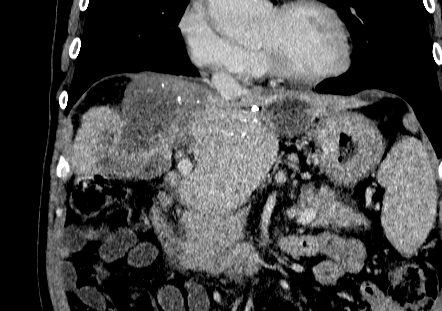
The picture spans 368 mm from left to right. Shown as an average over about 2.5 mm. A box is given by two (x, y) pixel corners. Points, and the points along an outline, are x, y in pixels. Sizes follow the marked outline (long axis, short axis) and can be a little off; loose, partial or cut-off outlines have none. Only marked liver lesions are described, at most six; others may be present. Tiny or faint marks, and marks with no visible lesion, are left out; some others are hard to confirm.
CT of the liver, coronal reformat, narrow liver window (level 60, width 200 HU).
FINDINGS: One marked liver lesion appears as at least two separate parts on this plane. (1a) Large lobulated hypoattenuating part, mainly in the right lobe, abutting the liver capsule, at (156, 106). (1b) Rounded hypoattenuating part, 41 by 35 mm, in the left hepatic lobe, outline (284, 94) (297, 95) (301, 99) (309, 103) (311, 107) (311, 119) (306, 129) (294, 132) (293, 134) (283, 135) (279, 134) (264, 119) (263, 113) (269, 103) (275, 100) (277, 97). Part 1a measures about 40 HU against about 75 HU in the liver around it. It could be a cluster of lesions or two adjacent lesions that have merged.